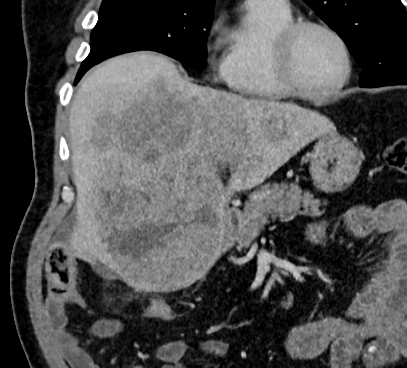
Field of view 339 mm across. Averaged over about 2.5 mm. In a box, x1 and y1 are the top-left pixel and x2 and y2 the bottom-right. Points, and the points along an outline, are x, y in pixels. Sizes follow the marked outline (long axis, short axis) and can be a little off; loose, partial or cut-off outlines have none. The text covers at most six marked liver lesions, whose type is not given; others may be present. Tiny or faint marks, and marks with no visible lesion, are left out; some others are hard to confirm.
Portal venous liver CT, coronal reconstruction, soft-tissue window.
- Findings: One marked liver lesion appears as two separate parts on this plane. (1a) Large hypoattenuating part in the liver, at (157, 220). (1b) Rounded hypoattenuating part, 25 x 24 mm, in the left hepatic lobe, outline 269,114 282,115 286,120 287,136 281,141 273,142 261,136 260,132 261,121.
- Appearance: Part 1a's attenuation is about 65 HU; the adjacent liver is about 100 HU. It is partially enhancing, ranging from about 25 to 90 HU. Its outline is notched, as when neighboring lesions touch.